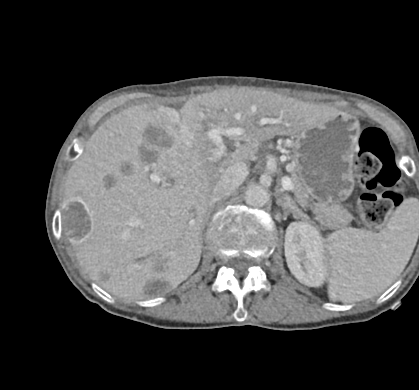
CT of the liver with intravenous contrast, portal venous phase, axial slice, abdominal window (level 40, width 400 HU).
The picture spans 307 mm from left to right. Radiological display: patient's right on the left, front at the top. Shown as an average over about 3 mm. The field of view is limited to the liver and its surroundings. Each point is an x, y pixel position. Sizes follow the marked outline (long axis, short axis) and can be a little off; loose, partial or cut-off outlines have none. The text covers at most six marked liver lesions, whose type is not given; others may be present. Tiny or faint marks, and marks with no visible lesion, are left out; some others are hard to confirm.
- Findings: There are at least seven marked areas on this slice; they are parts of at least five liver lesions. (1) 29 by 22 mm hypoattenuating, poorly enhancing lesion mainly in the right lobe, at (156, 138). (2a) Lobulated hypoattenuating part in the right liver lobe, at (81, 224). This slice passes near its lower end. (2b) Oval poorly enhancing, hypoattenuating part, in the right liver lobe, posteriorly, at (157, 287). This slice passes near its lower end. (2c) Oval hypoattenuating part, in the right liver lobe, toward the back, at (160, 260). This slice passes near its lower end. (3) Poorly enhancing, hypoattenuating lesion, 10 by 10 mm, in the right liver lobe, at (109, 181). (4) 10 by 10 mm rounded hypoattenuating, poorly enhancing lesion in the right lobe, at (126, 168).
- Appearance: Lesion 1 is hypoattenuating to the liver parenchyma by about 50 HU (55 versus 105 HU).
- Impression: Multiple liver lesions in the right lobe. All are hypoattenuating to the liver.